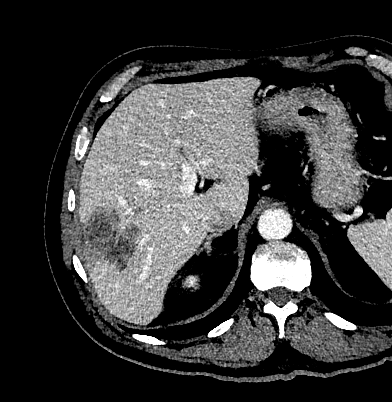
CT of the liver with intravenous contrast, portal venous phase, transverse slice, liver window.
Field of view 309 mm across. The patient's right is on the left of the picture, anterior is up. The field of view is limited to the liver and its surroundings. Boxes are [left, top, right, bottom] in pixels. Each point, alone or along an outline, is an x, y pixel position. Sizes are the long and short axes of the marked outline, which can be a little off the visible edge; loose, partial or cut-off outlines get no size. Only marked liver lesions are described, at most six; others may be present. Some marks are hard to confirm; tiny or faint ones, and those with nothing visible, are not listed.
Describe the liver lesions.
This slice shows a hypoattenuating, poorly enhancing lesion in the right lobe, about 52 x 49 mm.
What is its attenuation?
Its attenuation is about 60 HU; the adjacent liver is about 110 HU.
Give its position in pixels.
Its edge follows 99,208 115,210 119,214 124,224 134,225 138,229 136,236 136,249 129,258 126,267 123,269 119,269 107,261 97,260 88,257 84,255 78,247 78,233 81,226 89,215.